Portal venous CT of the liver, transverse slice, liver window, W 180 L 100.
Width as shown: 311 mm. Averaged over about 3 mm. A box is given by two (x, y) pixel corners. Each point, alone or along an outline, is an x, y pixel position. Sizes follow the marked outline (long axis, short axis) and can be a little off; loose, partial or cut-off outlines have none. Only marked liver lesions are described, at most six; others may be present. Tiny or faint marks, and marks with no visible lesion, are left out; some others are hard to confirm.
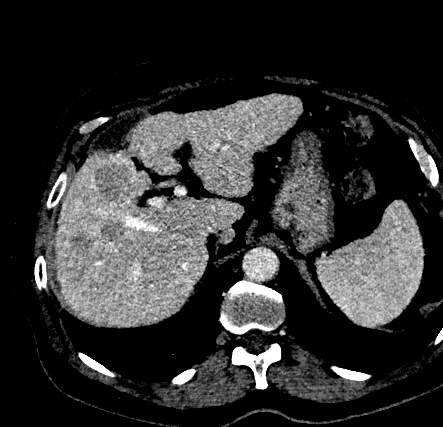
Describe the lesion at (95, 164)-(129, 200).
Round hypoattenuating focal lesion in the right liver lobe, about 27 x 26 mm. It is hypoattenuating to the liver parenchyma by about 20 HU (100 versus 120 HU).
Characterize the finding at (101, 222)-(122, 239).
Hypoattenuating focal lesion in the right lobe, about 16 x 13 mm. It measures about 95 HU against about 125 HU in the liver around it.